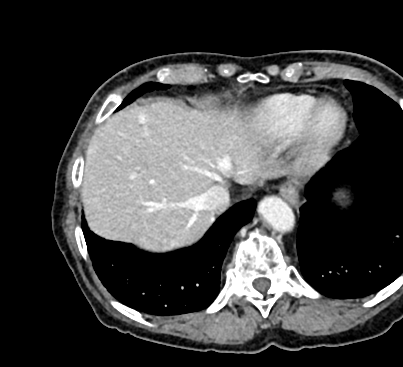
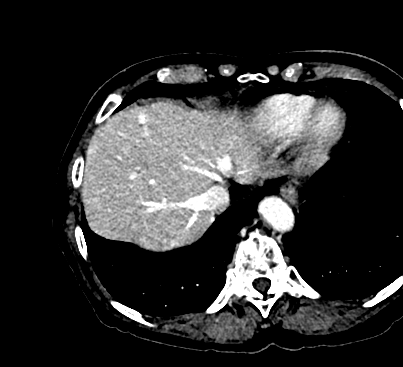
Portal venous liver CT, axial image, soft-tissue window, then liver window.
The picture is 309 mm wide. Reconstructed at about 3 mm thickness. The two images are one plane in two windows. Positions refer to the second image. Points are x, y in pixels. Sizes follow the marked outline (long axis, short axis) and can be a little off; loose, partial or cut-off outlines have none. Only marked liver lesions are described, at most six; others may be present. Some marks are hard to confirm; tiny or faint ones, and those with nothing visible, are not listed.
Hyperattenuating focal lesion in the right liver lobe, anteriorly, about 6 mm. At this size it is too small to characterize. Position: (142, 117).